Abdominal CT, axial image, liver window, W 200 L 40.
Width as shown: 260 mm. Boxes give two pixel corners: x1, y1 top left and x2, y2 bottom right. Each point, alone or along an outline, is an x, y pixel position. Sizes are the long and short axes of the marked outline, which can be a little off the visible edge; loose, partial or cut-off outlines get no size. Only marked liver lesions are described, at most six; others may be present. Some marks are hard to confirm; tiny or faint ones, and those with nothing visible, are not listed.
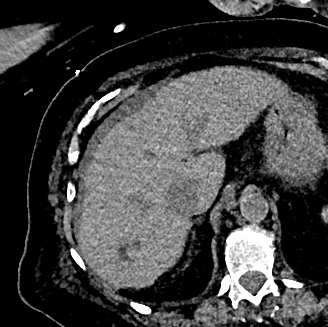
- Findings: This slice shows a hypoattenuating lesion in the right hepatic lobe, posteriorly.
- Appearance: Its attenuation is about 20 HU; the adjacent liver is about 50 HU.
- Position: It lies at (126, 251).
- Impression: Hypoattenuating lesion in the right hepatic lobe on this slice.